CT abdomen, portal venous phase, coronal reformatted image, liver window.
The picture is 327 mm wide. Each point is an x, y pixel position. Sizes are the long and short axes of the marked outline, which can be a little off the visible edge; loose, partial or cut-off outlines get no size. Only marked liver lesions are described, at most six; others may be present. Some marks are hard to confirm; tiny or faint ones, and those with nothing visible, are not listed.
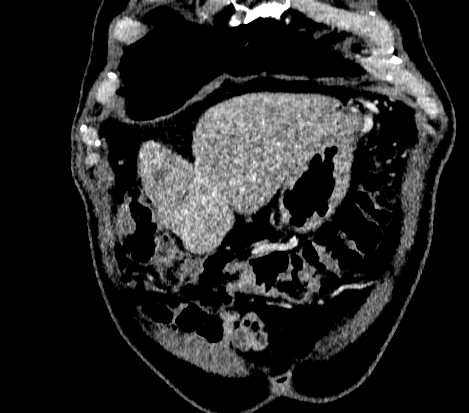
Lesion with heterogeneous contrast enhancement in the liver, about 34 by 34 mm. Location on the image: (170, 186).